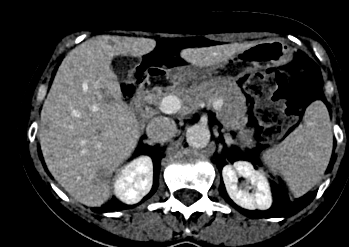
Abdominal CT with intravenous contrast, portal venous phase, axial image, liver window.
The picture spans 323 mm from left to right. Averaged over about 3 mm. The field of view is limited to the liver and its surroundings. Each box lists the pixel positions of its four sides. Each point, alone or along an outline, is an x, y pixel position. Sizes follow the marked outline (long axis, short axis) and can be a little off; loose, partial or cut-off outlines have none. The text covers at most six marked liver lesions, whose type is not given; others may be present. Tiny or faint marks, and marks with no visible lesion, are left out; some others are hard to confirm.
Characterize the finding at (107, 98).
Hypoattenuating focal lesion in the right hepatic lobe. It is hypoattenuating to the liver parenchyma by about 30 HU (80 versus 110 HU).
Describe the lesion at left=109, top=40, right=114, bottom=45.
Hypoattenuating lesion in the liver, about 6 mm. It is too small to characterize.